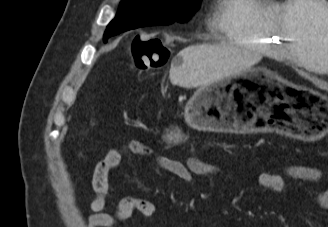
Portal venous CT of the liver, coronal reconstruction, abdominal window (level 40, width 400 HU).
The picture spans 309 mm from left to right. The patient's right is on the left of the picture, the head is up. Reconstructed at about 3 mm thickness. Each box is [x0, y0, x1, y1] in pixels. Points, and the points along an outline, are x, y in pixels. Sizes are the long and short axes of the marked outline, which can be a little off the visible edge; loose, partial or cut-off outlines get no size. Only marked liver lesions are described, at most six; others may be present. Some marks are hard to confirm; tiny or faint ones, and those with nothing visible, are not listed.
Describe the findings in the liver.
There is a round hypoattenuating focal lesion in the left liver lobe, measuring about 13 x 11 mm.
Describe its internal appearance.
It measures about 10 HU against about 80 HU in the liver around it. Its margin is well defined.
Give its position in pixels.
It lies within [171, 56, 183, 67].